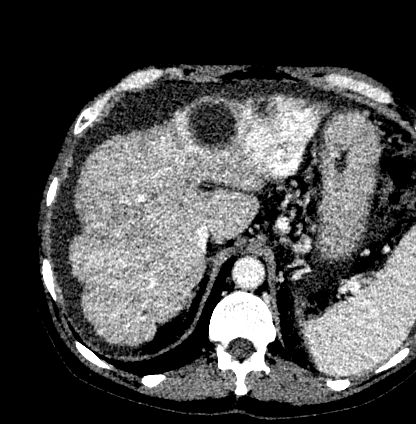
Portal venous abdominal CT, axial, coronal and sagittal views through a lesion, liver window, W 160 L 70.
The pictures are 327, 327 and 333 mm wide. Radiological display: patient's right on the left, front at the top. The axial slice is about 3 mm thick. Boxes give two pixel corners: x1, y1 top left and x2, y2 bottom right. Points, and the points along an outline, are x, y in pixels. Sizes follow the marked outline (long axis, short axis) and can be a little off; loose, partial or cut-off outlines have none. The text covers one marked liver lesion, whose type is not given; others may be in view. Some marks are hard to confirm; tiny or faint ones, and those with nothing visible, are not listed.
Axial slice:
This slice shows a round hypoattenuating lesion in the left lobe, about 42 x 38 mm. It is hypoattenuating to the liver parenchyma by about 80 HU (20 versus 100 HU). Its bounding box is x1=188 y1=102 x2=235 y2=149.
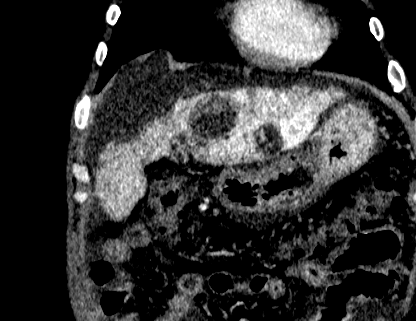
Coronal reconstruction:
44 x 35 mm. It lies within x1=188 y1=93 x2=236 y2=144.
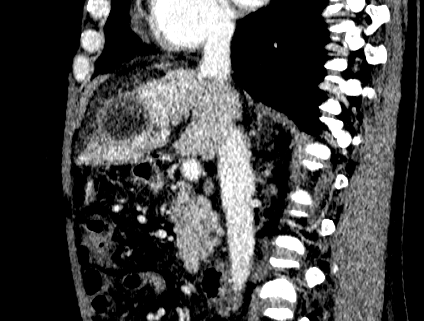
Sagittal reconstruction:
40 x 37 mm. Its bounding box is x1=102 y1=94 x2=149 y2=140.
Summary: The lesion is 3.9 x 3.8 x 4.1 cm in extent (transverse x anteroposterior x craniocaudal), about 29 mL.